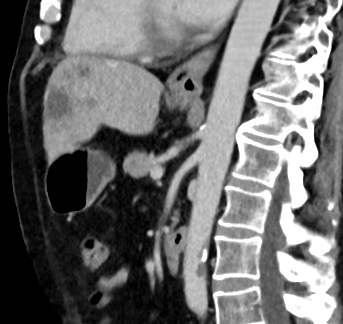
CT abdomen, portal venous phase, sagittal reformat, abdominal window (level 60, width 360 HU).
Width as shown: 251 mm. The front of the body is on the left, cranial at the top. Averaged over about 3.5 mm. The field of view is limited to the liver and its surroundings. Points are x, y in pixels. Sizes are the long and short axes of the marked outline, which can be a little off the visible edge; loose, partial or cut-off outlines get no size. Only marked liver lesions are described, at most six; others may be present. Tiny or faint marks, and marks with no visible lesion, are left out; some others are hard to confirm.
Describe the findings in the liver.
There is a lobulated hypoattenuating mass lesion in the left hepatic lobe, abutting the liver capsule.
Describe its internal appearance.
It is hypoattenuating to the liver parenchyma by about 30 HU (70 versus 100 HU). It is partially enhancing, ranging from about 25 to 100 HU. Its outline is notched, as when neighboring lesions touch.
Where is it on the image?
Location on the image: (63, 103).